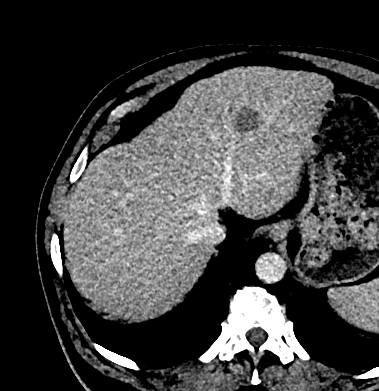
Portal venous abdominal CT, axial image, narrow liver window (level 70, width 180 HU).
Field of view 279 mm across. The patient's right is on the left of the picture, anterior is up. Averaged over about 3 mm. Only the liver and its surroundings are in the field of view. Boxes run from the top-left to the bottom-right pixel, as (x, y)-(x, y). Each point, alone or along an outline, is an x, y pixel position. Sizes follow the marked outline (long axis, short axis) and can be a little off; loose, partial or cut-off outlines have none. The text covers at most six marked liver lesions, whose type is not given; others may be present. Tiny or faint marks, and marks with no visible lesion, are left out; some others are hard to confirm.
FINDINGS: A round poorly enhancing, hypoattenuating focal lesion is seen in the left lobe; it measures about 2.1 x 1.9 cm on this slice. It measures about 45 HU against about 85 HU in the liver around it. Position: (234, 107)-(261, 132).
Summary: Round poorly enhancing, hypoattenuating focal lesion, 2.1 cm, in the left lobe.